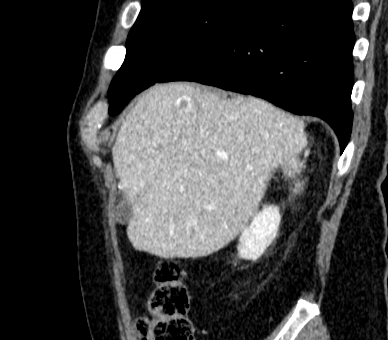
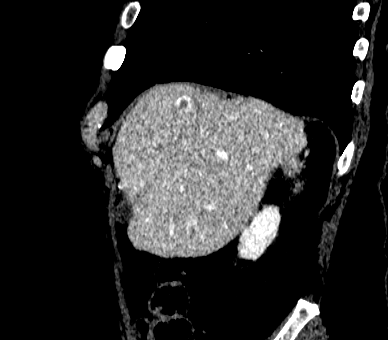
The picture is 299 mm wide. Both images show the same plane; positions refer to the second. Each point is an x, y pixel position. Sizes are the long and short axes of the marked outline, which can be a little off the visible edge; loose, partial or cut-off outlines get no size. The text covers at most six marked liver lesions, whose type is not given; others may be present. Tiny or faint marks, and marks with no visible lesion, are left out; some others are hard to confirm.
CT of the upper abdomen, portal venous phase, sagittal reformatted image, soft-tissue window, then liver window.
On this image: Hypoattenuating focal lesion in the right liver lobe. Location on the image: (182, 103).
IMPRESSION: Hypoattenuating focal lesion in the right liver lobe on this plane.